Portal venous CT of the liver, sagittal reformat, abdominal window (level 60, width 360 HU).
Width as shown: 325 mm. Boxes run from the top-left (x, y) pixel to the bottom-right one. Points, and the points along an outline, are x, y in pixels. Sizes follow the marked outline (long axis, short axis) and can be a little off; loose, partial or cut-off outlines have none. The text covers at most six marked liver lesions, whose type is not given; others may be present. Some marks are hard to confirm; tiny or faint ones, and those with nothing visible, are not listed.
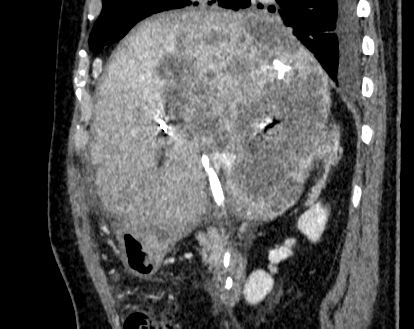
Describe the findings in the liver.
This plane shows two marked liver lesions. (1) Large lobulated hypoattenuating lesion, mainly in the right lobe, abutting the liver capsule, at (276, 118). (2) Rounded hypoattenuating lesion, 1.2 x 1.1 cm, in the liver, within (119, 191) to (132, 204).
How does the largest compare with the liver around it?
Lesion 1 measures about 70 HU against about 100 HU in the liver around it. Its attenuation is heterogeneous, from about 30 to 125 HU. It could be a cluster of lesions or two adjacent lesions that have merged. It contains markedly hyperattenuating material (over 1000 HU) at (281, 72).